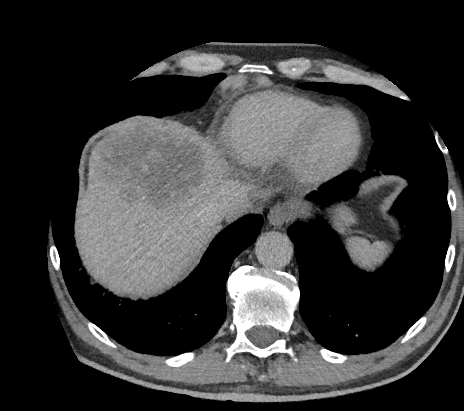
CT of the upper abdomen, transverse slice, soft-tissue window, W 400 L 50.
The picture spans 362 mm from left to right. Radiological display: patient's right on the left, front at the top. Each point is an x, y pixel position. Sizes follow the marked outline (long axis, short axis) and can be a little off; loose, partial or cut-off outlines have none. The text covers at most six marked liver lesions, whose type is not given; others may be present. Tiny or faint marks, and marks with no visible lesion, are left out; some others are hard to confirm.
Description: This slice shows an ovoid hypoattenuating lesion mostly in the right hepatic lobe, about 92 x 62 mm. Its attenuation is about 45 HU; the adjacent liver is about 80 HU.
Impression: Ovoid hypoattenuating lesion mostly in the right hepatic lobe, 9.2 cm on this slice.